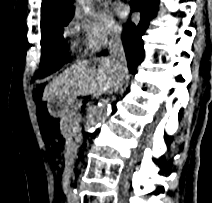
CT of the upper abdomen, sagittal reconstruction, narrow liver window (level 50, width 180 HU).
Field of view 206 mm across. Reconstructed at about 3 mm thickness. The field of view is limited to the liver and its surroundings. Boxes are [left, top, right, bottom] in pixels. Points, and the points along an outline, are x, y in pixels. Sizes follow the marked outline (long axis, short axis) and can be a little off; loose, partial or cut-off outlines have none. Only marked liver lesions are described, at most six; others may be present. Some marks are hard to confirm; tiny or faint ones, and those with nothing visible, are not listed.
- Findings: A round hypoattenuating lesion is seen in the liver; it measures about 13 by 11 mm on this plane.
- Appearance: It is hypoattenuating to the liver parenchyma by about 50 HU (15 versus 65 HU).
- Position: Its bounding box is [87, 58, 99, 68].
- Impression: Round hypoattenuating lesion in the liver, up to 1.3 cm here.